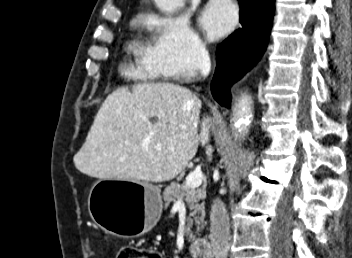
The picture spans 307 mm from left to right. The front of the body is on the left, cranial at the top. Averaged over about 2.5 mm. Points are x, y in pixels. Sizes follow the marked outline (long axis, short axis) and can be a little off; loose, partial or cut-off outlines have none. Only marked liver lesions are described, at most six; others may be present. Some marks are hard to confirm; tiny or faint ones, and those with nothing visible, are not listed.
Liver CT, portal venous phase, sagittal reformatted image, soft-tissue window, W 400 L 50.
FINDINGS: There is a hypoattenuating focal lesion in the liver, measuring about 8 mm. At this size it is too small to characterize. It lies at (153, 119).
IMPRESSION: Hypoattenuating focal lesion in the liver, 8 mm on this plane.